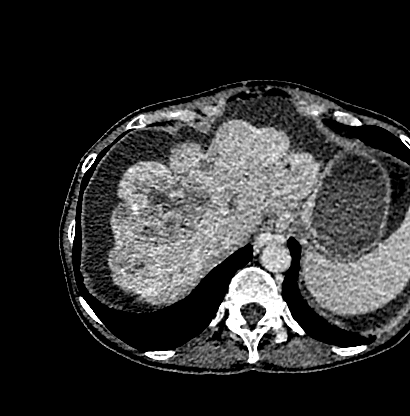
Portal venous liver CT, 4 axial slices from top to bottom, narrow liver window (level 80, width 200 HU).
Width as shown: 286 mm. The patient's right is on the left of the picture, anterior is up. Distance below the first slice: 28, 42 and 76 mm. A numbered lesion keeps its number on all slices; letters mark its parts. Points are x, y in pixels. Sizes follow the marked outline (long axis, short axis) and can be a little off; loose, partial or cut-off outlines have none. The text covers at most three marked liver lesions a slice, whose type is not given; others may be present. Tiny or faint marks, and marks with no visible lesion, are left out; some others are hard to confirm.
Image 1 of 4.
(1) There is a large lobulated hypoattenuating mass mostly in the right hepatic lobe. It is hypoattenuating to the liver parenchyma by about 20 HU (85 versus 105 HU). It shows heterogeneous contrast enhancement, from about 40 to 125 HU. Position: (159, 208).
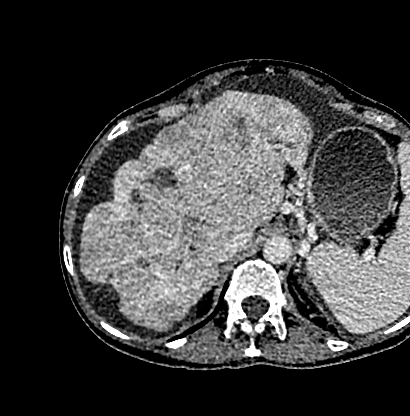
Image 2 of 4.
At least four marked liver lesions are seen on this slice. (1) Hypoattenuating lesion, mainly in the right lobe, at (162, 179). (2) Hypoattenuating lesion in the left lobe, at (237, 131). (3) Faintly hypoattenuating focal lesion in the liver, at (167, 138). Lesion 1 is hypoattenuating to the liver parenchyma by about 50 HU (55 versus 105 HU). It is partially enhancing, ranging from about 20 to 105 HU.
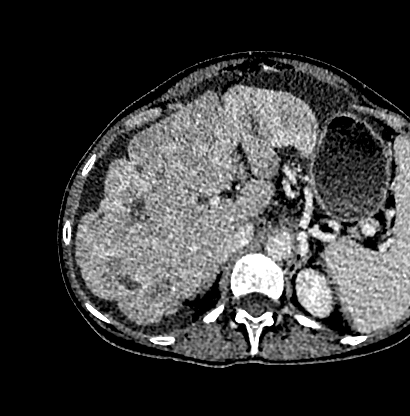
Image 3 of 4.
This slice shows at least five marked areas, which belong to at least four liver lesions. (1a) Lobulated hypoattenuating part, in the right hepatic lobe, at (141, 212). (4) Lobulated hypoattenuating focal lesion, in the right liver lobe, toward the back, at (113, 279). (5) Hypoattenuating focal lesion in the right hepatic lobe, toward the back, at (162, 290). Part 1a measures about 80 HU against about 100 HU in the liver around it. It is partially enhancing, ranging from about 30 to 110 HU.
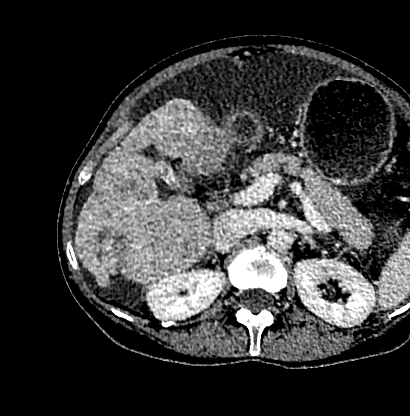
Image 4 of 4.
This slice shows at least two marked liver lesions. (6) Hypoattenuating focal lesion in the right hepatic lobe, at (119, 242). (1) Hypoattenuating lesion, in the right liver lobe, at (131, 185). This slice passes near its lower end. Lesion 6's attenuation is about 65 HU; the adjacent liver is about 105 HU.
Summary: These slices show seven marked liver lesions in both lobes.